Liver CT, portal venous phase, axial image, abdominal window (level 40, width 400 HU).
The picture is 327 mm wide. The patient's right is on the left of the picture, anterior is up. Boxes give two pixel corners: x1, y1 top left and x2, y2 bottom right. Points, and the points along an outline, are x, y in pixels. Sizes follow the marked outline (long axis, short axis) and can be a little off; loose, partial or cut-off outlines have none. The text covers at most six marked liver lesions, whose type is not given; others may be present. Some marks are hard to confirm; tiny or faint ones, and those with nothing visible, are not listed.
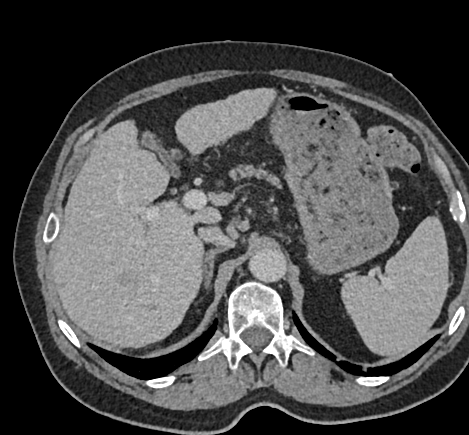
Findings: Oval hypoattenuating lesion in the right hepatic lobe, posteriorly, about 16 x 11 mm. It is hypoattenuating to the liver parenchyma by about 20 HU (70 versus 90 HU). Location on the image: x1=117 y1=271 x2=139 y2=286.
Impression: Oval hypoattenuating lesion in the right hepatic lobe, up to 1.6 cm here.